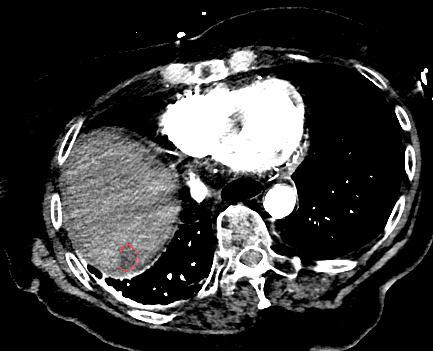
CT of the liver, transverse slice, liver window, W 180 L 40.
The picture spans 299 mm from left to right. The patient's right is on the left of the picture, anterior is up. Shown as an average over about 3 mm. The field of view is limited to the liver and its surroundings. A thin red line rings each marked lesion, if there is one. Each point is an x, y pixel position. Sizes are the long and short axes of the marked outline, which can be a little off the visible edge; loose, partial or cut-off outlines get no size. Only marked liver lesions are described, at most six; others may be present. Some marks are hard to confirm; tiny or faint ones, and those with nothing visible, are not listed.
- Findings: An oval hypoattenuating lesion is seen in the right hepatic lobe, posteriorly; it measures about 17 x 12 mm on this slice.
- Appearance: It measures about 25 HU against about 55 HU in the liver around it.
- Impression: Oval hypoattenuating lesion in the right hepatic lobe, 1.7 cm on this slice.